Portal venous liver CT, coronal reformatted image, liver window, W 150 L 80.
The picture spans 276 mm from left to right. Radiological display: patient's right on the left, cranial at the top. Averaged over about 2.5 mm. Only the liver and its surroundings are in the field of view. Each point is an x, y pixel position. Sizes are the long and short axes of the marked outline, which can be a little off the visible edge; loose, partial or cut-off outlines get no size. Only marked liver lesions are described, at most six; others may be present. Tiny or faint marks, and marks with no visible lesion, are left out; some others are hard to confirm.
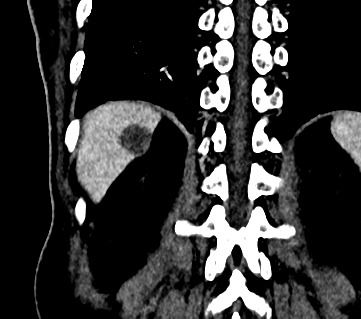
Rounded hypoattenuating, poorly enhancing focal lesion in the right lobe, subcapsular, about 2.5 x 2.4 cm. Its attenuation is about 35 HU; the adjacent liver is about 100 HU.